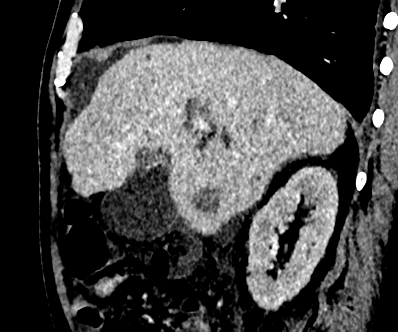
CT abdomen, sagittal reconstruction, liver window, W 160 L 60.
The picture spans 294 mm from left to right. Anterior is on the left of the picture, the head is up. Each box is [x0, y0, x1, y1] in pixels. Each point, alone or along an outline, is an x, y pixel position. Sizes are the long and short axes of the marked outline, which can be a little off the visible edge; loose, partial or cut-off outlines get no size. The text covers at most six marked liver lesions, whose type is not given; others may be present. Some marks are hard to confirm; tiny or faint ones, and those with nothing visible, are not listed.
Four focal liver lesions are marked on this plane. (1) Hypoattenuating lesion, 2.4 x 2.2 cm, in the liver, outline 205,187 221,188 222,193 220,208 215,214 202,213 193,205 193,195. (2) Hypoattenuating lesion in the liver, at (142, 151). (3) Hypoattenuating focal lesion, 0.5 x 0.3 cm, in the right lobe, outline 254,175 258,176 259,178 254,178. (4) 0.4 cm hypoattenuating lesion in the liver, outline 146,56 150,56 149,59 146,59. At this size, lesions 3 and 4 are too small to characterize. Lesion 1's attenuation is about 40 HU; the adjacent liver is about 85 HU.